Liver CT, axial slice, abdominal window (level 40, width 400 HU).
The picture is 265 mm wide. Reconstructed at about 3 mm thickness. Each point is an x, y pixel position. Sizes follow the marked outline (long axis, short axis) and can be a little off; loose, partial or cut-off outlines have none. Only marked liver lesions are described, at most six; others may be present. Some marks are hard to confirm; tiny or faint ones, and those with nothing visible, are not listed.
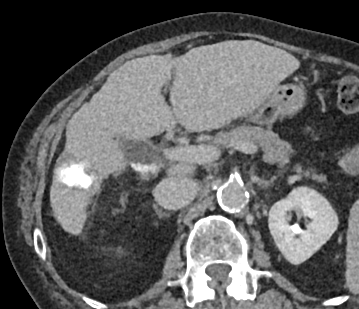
Ovoid markedly hyperattenuating mass in the right hepatic lobe, subcapsular, about 3.2 x 1.9 cm. It is heterogeneous. A markedly hyperattenuating focus of over 500 HU lies within it.